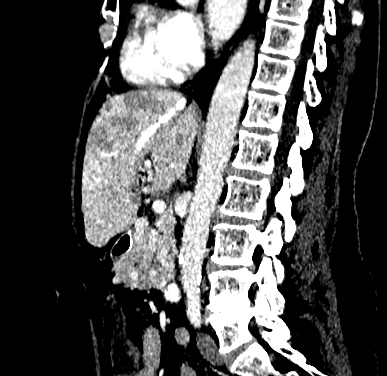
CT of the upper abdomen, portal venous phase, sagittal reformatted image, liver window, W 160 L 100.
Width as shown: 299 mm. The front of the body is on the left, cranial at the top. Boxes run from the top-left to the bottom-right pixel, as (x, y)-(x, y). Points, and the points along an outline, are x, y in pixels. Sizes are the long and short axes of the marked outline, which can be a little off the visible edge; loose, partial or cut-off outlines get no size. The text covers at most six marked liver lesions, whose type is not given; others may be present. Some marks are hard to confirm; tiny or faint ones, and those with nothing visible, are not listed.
FINDINGS: There are three marked areas on this plane; they are parts of two liver lesions. (1a) Hypoattenuating part, 35 by 15 mm, in the left hepatic lobe, within (123, 92)-(166, 114). (2) Hypoattenuating lesion in the left hepatic lobe, at (99, 135). (1b) Oval hypoattenuating part, 20 by 13 mm, in the left hepatic lobe, within (112, 114)-(137, 130). Part 1a's attenuation is about 105 HU; the adjacent liver is about 135 HU.
Impression: Multiple liver lesions in the left lobe. All are hypoattenuating to the liver.